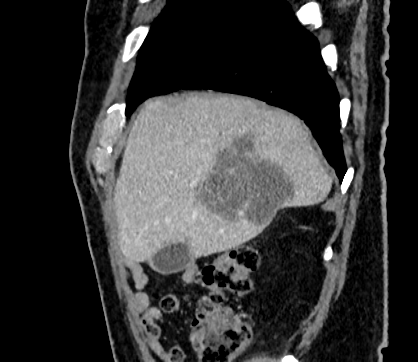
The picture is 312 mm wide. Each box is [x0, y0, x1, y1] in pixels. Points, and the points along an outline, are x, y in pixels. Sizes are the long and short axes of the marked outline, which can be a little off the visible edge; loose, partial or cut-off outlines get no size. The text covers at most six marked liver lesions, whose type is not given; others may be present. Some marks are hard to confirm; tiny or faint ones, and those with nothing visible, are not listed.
Liver CT, sagittal reformatted image, abdominal window (level 50, width 350 HU).
Description: This plane shows a hypoattenuating lesion in the right liver lobe, about 7.5 x 6.4 cm. Its attenuation is about 35 HU; the adjacent liver is about 100 HU. Outline: 248,133 253,137 257,152 280,166 292,181 294,190 292,199 276,209 263,224 254,224 245,217 231,221 221,219 196,201 196,185 211,171 219,151 228,147 234,138.
IMPRESSION: Hypoattenuating lesion in the right liver lobe, 7.5 cm on this plane.